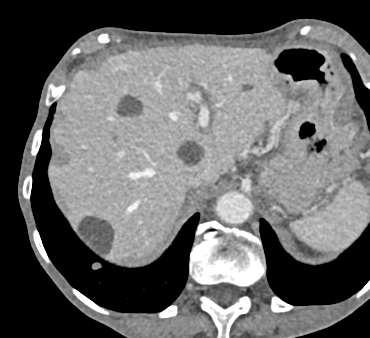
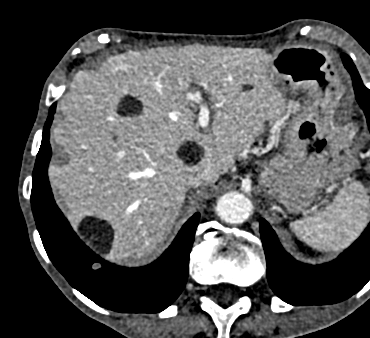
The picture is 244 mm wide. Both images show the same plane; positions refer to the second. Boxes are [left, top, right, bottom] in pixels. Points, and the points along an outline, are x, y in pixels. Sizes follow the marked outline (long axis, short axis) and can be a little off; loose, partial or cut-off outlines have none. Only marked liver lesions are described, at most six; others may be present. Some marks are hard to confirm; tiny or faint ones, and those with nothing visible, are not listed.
CT of the upper abdomen, portal venous phase, transverse slice, soft-tissue window, then liver window.
This slice shows at least four marked liver lesions. (1) Oval hypoattenuating lesion, 2.7 x 2.0 cm, in the right lobe, toward the back, within [78, 217, 113, 253]. (2) 1.7 x 1.5 cm rounded hypoattenuating focal lesion in the liver, within [178, 142, 202, 164]. (3) Rounded hypoattenuating lesion, 1.6 x 1.4 cm, in the liver, within [118, 96, 141, 115]. (4) Hypoattenuating lesion, 0.7 x 0.5 cm, in the left liver lobe, within [242, 84, 252, 91]. At this size, lesion 4 is too small to characterize. Lesion 1 is hypoattenuating to the liver parenchyma by about 95 HU (25 versus 120 HU). It is well defined.